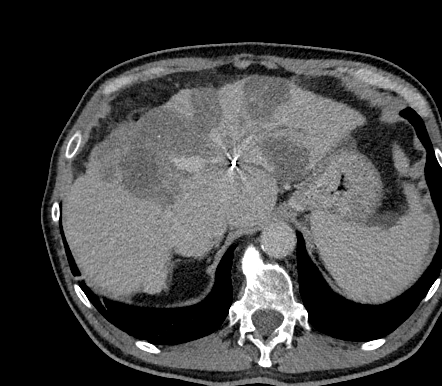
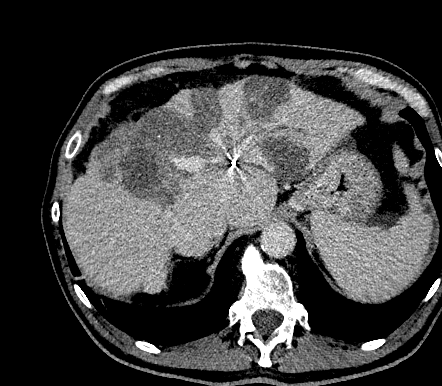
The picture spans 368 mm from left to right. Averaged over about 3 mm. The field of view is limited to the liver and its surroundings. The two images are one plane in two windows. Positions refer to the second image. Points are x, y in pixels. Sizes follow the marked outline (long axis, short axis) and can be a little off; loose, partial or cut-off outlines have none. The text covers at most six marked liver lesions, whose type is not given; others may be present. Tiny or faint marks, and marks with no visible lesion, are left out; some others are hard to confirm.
CT abdomen, axial image, shown in an abdominal window and a narrow liver window.
{"findings": "This slice shows five marked areas that join into one lesion outside it. (1a) Lobulated hypoattenuating part, 120 x 75 mm overall, mainly in the right lobe, at (138, 155). (1b) 45 x 36 mm hypoattenuating part in the left lobe, subcapsular, at (263, 95). (1c) Hypoattenuating part, 45 x 35 mm, in the left hepatic lobe, at (289, 160). (1d) Hypoattenuating part, in the left liver lobe, at (242, 121). (1e) Hypoattenuating part in the left lobe, at (228, 138).", "appearance": "Part 1a is hypoattenuating to the liver parenchyma by about 40 HU (40 versus 80 HU). It could be a cluster of lesions or two adjacent lesions that have merged."}